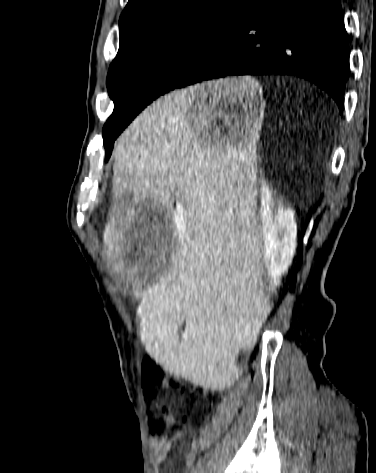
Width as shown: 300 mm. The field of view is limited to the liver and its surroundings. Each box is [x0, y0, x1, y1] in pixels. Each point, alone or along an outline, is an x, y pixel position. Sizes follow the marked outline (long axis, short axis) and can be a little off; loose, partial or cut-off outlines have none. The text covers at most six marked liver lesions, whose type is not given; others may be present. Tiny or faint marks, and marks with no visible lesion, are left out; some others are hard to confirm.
Portal venous CT of the liver, sagittal reformatted image, liver window, W 180 L 70.
- Findings: This plane shows three marked liver lesions. (1) 7.8 x 5.1 cm oval hypoattenuating lesion in the right liver lobe, within [111, 193, 175, 287]. (2) Hypoattenuating mass lesion, 6.2 x 5.8 cm, in the right lobe, within [185, 80, 261, 147]. (3) Ovoid hypoattenuating lesion, 1.7 x 1.2 cm, in the right liver lobe, toward the back, within [236, 348, 250, 367].
- Appearance: Lesion 1's attenuation is about 65 HU; the adjacent liver is about 95 HU.
- Impression: Multiple liver lesions in the right lobe, up to 7.8 cm here. All are hypoattenuating to the liver.